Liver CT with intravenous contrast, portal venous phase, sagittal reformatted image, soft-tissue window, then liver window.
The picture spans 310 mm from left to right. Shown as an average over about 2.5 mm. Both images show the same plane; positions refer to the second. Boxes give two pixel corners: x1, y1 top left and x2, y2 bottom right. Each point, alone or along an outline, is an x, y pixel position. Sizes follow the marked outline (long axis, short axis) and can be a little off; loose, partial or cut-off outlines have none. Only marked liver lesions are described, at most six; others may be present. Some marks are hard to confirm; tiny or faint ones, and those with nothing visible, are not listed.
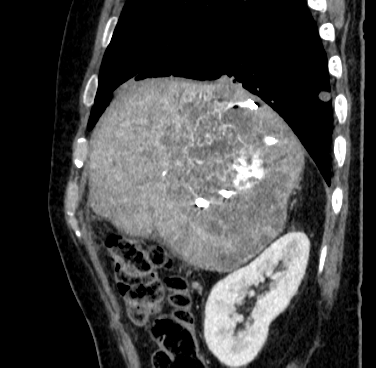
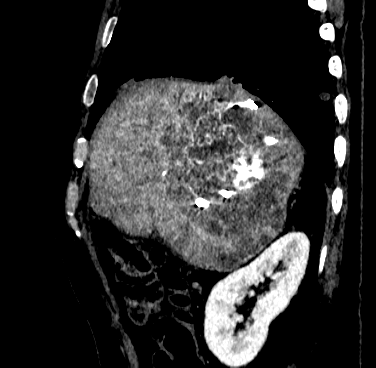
Findings: This plane shows at least two marked areas that join into one lesion outside it. (1a) Large heterogeneous part, in the right lobe, subcapsular, at (242, 162). (1b) Hypoattenuating part, 8 mm, in the liver, outline 149,205 152,205 154,207 153,213 150,213 147,210. Part 1a is heterogeneous, ranging from about 40 to 205 HU. It contains markedly hyperattenuating material (over 300 HU) at (257, 173).